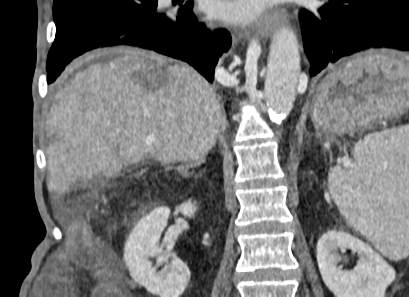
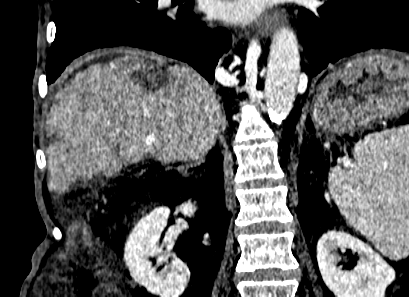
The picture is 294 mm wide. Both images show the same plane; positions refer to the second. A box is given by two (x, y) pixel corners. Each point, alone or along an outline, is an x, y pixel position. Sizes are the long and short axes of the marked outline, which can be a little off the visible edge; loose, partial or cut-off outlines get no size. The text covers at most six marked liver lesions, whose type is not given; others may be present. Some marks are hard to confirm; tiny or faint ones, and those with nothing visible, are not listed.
CT abdomen, portal venous phase, coronal reformat, shown in an abdominal window and a narrow liver window.
Description: Hypoattenuating, poorly enhancing mass in the right liver lobe. It measures about 55 HU against about 85 HU in the liver around it. Position: (147, 73).
IMPRESSION: Hypoattenuating, poorly enhancing mass in the right liver lobe.